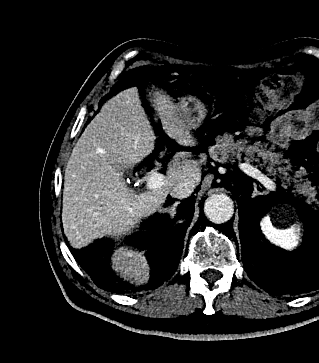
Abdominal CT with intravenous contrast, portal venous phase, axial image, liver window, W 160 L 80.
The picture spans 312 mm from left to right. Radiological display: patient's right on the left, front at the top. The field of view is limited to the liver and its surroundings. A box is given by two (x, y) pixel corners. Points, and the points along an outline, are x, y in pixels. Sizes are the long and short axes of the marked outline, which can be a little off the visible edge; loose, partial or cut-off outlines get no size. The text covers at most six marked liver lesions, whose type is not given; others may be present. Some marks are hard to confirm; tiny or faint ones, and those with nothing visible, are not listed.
{"findings": "This slice shows a slightly hypoattenuating lesion in the right hepatic lobe, posteriorly, subcapsular. It is larger on the slices above.", "appearance": "It is hypoattenuating to the liver parenchyma by about 15 HU (80 versus 95 HU).", "position": "(130, 263).", "impression": "Slightly hypoattenuating lesion in the right hepatic lobe."}